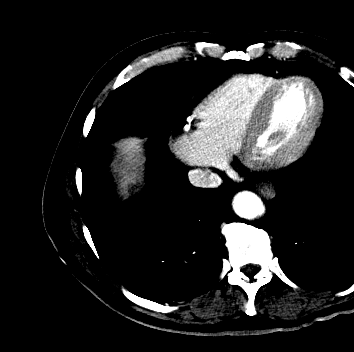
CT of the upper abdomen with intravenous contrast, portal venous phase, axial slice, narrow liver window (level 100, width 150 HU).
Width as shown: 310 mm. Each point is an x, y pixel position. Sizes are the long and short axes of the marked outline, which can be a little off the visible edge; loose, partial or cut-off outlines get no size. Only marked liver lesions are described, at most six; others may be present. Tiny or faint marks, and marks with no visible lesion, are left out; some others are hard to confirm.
FINDINGS: There is a lesion in the right hepatic lobe. This slice passes near its upper end. Location on the image: (134, 194).
Impression: Lesion in the right hepatic lobe on this slice.